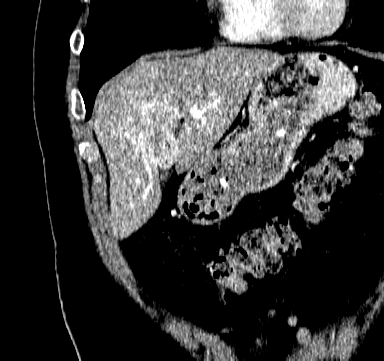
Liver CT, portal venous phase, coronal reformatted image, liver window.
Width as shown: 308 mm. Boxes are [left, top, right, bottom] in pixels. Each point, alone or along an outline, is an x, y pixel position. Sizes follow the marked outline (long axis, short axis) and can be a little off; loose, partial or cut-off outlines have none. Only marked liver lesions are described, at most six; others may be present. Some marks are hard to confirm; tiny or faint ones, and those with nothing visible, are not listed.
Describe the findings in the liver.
This plane shows a slightly hyperattenuating lesion in the liver.
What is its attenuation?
It is hyperattenuating to the liver parenchyma by about 15 HU (105 versus 90 HU). It enhances unevenly, from about 65 to 145 HU.
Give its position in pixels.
Location on the image: (147, 129).